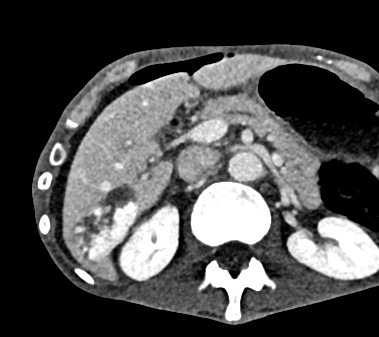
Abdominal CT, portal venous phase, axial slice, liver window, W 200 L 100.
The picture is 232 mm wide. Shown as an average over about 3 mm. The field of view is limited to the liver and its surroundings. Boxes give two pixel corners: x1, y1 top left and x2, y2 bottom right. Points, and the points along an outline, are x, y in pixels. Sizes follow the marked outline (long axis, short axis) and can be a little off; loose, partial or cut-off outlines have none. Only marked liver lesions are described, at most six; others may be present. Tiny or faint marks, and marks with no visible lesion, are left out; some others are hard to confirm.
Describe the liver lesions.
Heterogeneously enhancing mass lesion in the right hepatic lobe, posteriorly, about 50 x 32 mm.
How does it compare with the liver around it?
It ranges from about 45 to 200 HU.
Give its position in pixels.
Location on the image: x1=74 y1=183 x2=139 y2=261.